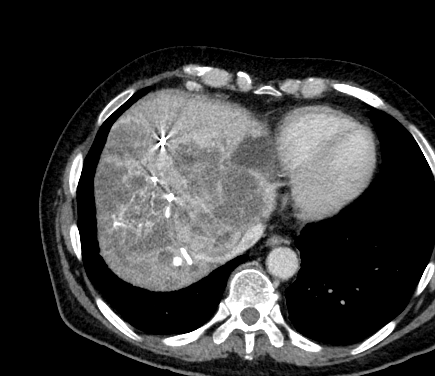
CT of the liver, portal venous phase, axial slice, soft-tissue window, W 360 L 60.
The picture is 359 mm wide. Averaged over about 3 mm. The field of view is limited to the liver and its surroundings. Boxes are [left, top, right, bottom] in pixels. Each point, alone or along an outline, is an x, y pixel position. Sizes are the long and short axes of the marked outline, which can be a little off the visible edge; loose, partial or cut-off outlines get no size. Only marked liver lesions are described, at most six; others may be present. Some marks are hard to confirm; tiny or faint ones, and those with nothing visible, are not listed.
- Findings: There is a large hypoattenuating lesion in the liver, abutting the liver capsule.
- Appearance: It is hypoattenuating to the liver parenchyma by about 40 HU (75 versus 115 HU). Its attenuation is heterogeneous, from about 40 to 130 HU. Its outline is notched, as when neighboring lesions touch. A markedly hyperattenuating focus of over 500 HU lies within it at (183, 251).
- Position: (155, 236).
- Impression: Large hypoattenuating lesion in the liver on this slice.